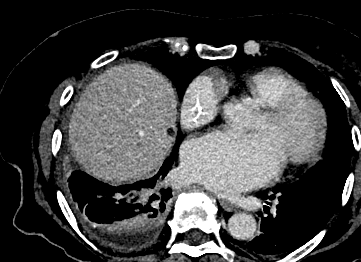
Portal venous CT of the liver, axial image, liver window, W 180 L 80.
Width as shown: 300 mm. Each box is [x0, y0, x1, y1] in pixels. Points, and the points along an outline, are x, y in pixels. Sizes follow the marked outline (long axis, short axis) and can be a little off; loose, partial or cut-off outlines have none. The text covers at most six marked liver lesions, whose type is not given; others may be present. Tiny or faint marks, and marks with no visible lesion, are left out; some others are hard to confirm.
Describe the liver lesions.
Hypoattenuating lesion in the liver, about 0.7 cm. It is too small to characterize.
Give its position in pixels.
Position: [167, 128, 174, 135].